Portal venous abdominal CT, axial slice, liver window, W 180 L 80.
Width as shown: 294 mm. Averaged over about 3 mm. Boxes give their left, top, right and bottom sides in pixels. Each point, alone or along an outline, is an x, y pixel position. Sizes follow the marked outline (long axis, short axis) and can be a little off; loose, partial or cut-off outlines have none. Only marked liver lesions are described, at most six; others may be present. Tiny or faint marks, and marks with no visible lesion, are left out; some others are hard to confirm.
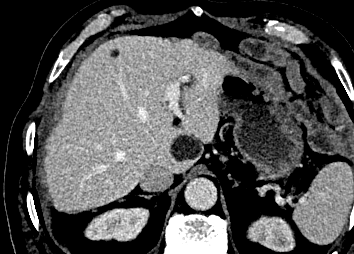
Two focal liver lesions are marked on this slice. (1) 25 x 20 mm hypoattenuating lesion in the liver, within left=172, top=136, right=200, bottom=160. (2) 7 mm hypoattenuating focal lesion in the liver, within left=111, top=50, right=118, bottom=57. Lesion 1 is hypoattenuating to the liver parenchyma by about 90 HU (15 versus 105 HU). Its margin is well defined.